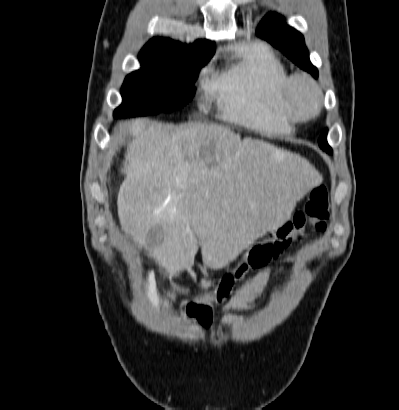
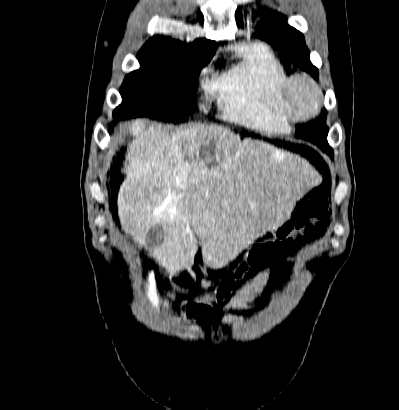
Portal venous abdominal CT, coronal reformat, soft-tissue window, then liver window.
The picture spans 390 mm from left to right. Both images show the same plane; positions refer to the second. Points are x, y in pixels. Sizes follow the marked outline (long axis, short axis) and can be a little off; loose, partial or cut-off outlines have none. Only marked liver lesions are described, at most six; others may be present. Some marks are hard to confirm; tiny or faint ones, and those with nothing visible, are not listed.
At least three marked liver lesions are seen on this plane. (1) Large heterogeneously enhancing mass lesion in the left lobe, at (207, 149). (2) Mildly hypoattenuating lesion, in the liver, at (136, 192). (3) 20 x 16 mm poorly enhancing, hypoattenuating lesion in the liver, at (156, 235).